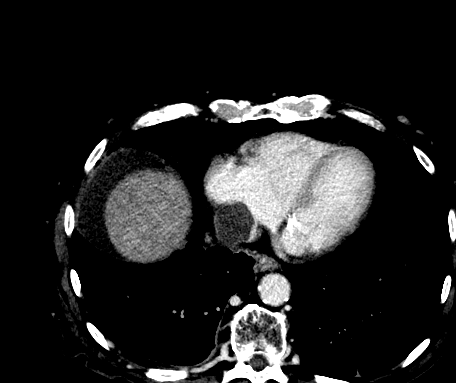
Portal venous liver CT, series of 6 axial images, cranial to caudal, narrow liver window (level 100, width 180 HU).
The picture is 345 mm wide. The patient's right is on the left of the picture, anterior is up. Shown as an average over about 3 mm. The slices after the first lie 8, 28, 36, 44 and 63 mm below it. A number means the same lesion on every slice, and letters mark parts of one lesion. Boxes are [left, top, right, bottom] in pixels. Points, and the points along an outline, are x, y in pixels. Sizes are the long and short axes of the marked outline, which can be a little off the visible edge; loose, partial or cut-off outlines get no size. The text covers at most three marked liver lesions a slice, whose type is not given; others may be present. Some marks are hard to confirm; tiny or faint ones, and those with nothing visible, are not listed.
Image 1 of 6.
(1) Hypoattenuating, poorly enhancing lesion in the liver. It is larger on the slices below. It measures about 45 HU against about 95 HU in the liver around it. It lies at (235, 223).
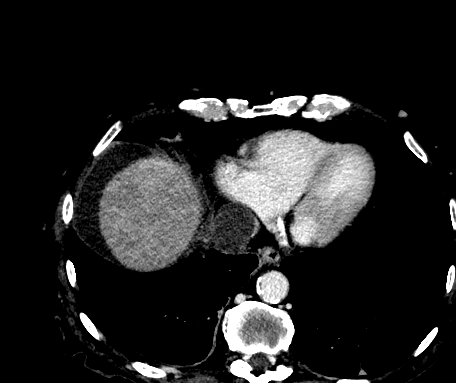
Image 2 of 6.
(1) Hypoattenuating, poorly enhancing lesion in the liver. This slice passes near its upper end. It measures about 40 HU against about 100 HU in the liver around it. Position: (231, 227).
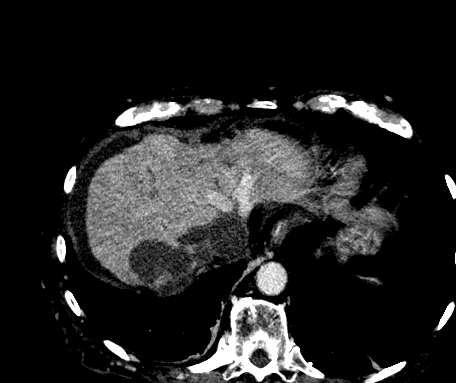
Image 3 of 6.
(1) This slice shows a poorly enhancing, hypoattenuating mass lesion in the liver, about 9.6 x 4.5 cm overall. It measures about 45 HU against about 105 HU in the liver around it. It may consist of adjoining lesions. Outline: 237,200 241,205 237,215 246,228 246,245 238,257 217,258 199,266 193,244 188,243 184,246 194,256 191,278 173,292 143,281 132,270 129,256 141,242 177,246 176,238 189,229 212,224.
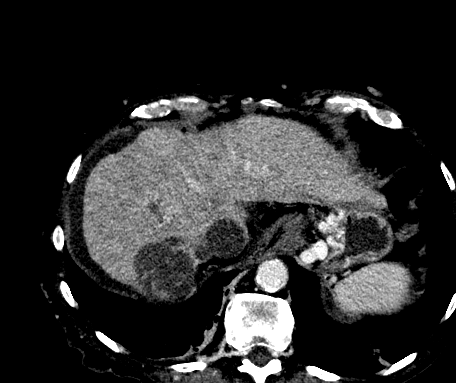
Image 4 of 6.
One marked liver lesion appears as three separate parts on this slice. (1a) Poorly enhancing, hypoattenuating part, 4.9 x 4.0 cm, in the right lobe, toward the back, within [134, 240, 193, 295]. (1b) Hypoattenuating, poorly enhancing part, 3.0 x 2.8 cm, in the liver, abutting the liver capsule, within [207, 219, 243, 257]. (1c) Hypoattenuating part in the liver, at (200, 253). Part 1a measures about 50 HU against about 100 HU in the liver around it.
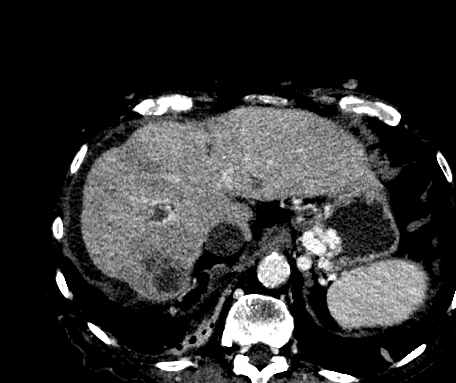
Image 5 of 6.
(1) A poorly enhancing, hypoattenuating lesion is seen in the right lobe, toward the back. This slice passes near its lower end. It is hypoattenuating to the liver parenchyma by about 35 HU (55 versus 90 HU). It lies at (168, 276).
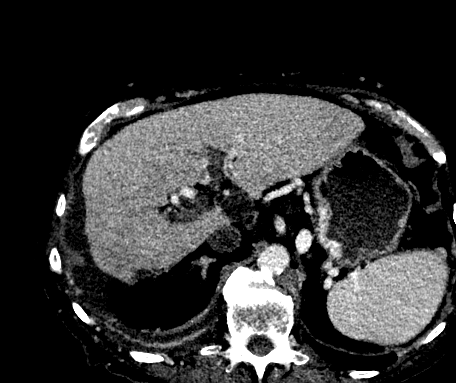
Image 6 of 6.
No focal liver lesion is marked on this slice.
Summary: Marked liver lesions in both lobes; areas that are separate on one slice join above or below it.